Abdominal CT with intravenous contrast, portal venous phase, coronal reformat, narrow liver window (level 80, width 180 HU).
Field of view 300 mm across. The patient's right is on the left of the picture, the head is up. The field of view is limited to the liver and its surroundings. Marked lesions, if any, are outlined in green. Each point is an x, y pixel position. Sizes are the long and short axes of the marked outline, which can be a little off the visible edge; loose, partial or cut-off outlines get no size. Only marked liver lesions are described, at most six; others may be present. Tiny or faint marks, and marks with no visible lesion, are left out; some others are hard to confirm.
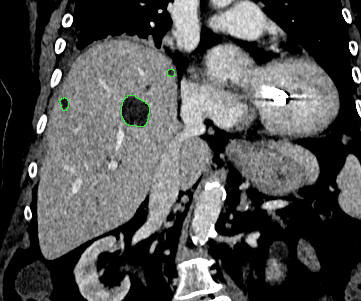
Findings: Three marked liver lesions are seen on this plane. (1) Hypoattenuating lesion, 27 by 23 mm, in the liver, at (134, 111). (2) Ovoid hypoattenuating focal lesion, 10 by 6 mm, in the right hepatic lobe, at (64, 102). (3) 6 mm hypoattenuating focal lesion in the liver, at (170, 72). Lesion 3 is too small to characterize. Lesion 1 measures about 10 HU against about 95 HU in the liver around it. It is well circumscribed.
Conclusion: Multiple liver lesions, up to 2.7 cm here. All are hypoattenuating to the liver.